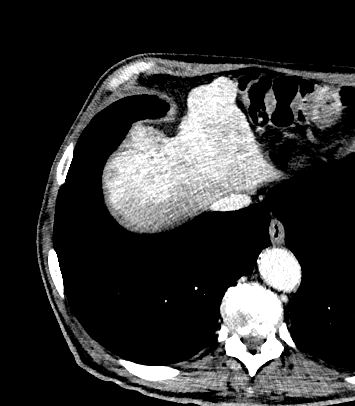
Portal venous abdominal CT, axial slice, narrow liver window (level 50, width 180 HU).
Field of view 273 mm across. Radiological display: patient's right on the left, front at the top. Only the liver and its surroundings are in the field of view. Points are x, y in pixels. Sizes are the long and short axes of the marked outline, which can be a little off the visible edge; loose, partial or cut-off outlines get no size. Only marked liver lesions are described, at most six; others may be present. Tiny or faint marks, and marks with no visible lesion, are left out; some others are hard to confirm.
Findings: Lesion in the right liver lobe, abutting the liver capsule, about 11 x 10 mm. It lies at (111, 173).
Summary: Lesion in the right liver lobe, 1.1 cm on this slice.